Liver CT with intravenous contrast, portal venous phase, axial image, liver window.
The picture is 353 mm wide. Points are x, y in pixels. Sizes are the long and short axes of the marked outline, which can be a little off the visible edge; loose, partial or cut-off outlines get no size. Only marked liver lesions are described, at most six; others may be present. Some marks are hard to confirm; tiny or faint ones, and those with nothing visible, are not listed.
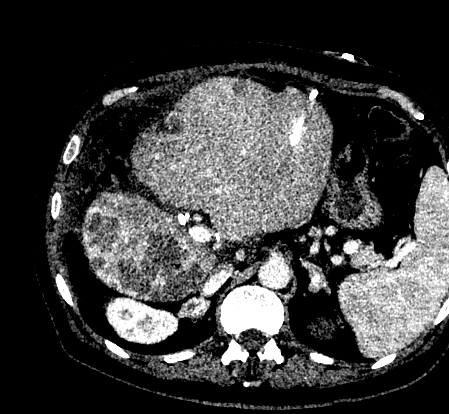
Three marked liver lesions are seen on this slice. (1) Large hypoattenuating mass lesion, mainly in the right lobe, subcapsular, at (136, 248). (2) Hypoattenuating, poorly enhancing focal lesion, 18 x 14 mm, in the liver, at (174, 126). (3) Round hypoattenuating lesion, 12 x 12 mm, in the left liver lobe, at (240, 87). Lesion 1 measures about 75 HU against about 100 HU in the liver around it. It shows heterogeneous contrast enhancement, from about 40 to 120 HU.